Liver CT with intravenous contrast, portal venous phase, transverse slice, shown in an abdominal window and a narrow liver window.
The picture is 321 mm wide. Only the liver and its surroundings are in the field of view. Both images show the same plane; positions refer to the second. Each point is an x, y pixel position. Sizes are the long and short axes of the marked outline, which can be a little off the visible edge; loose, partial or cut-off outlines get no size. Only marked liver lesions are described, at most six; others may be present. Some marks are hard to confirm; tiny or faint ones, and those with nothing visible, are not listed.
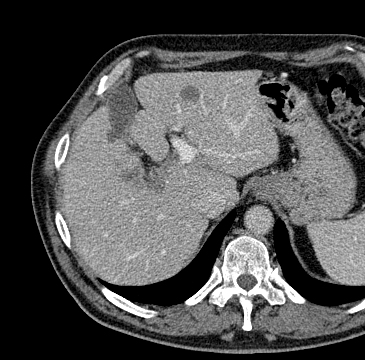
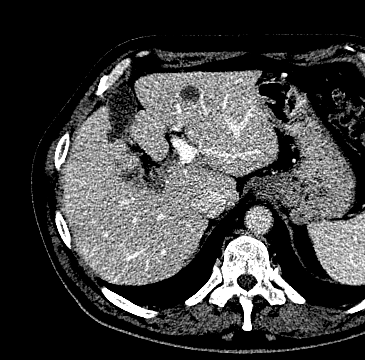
- Findings: This slice shows three marked areas, which belong to two liver lesions. (1a) Poorly enhancing, hypoattenuating part in the right hepatic lobe, at (135, 175). It is larger on the slices above. (2) Rounded hypoattenuating lesion, 18 by 15 mm, in the left hepatic lobe, at (189, 93). (1b) Hypoattenuating, poorly enhancing part, in the right liver lobe, at (155, 183). This slice passes near its lower end.
- Appearance: Part 1a's attenuation is about 50 HU; the adjacent liver is about 90 HU.
- Impression: Multiple liver lesions in both lobes. All are hypoattenuating to the liver.